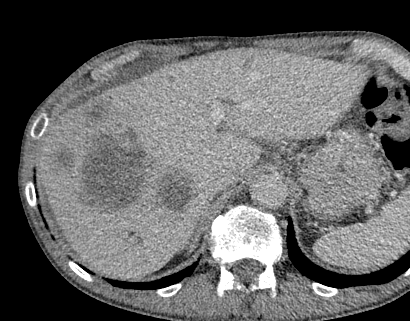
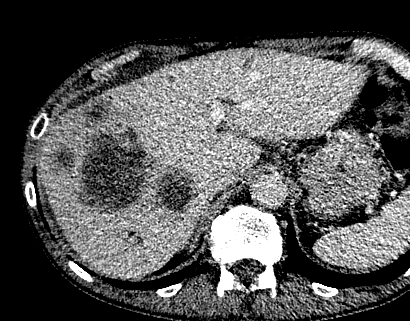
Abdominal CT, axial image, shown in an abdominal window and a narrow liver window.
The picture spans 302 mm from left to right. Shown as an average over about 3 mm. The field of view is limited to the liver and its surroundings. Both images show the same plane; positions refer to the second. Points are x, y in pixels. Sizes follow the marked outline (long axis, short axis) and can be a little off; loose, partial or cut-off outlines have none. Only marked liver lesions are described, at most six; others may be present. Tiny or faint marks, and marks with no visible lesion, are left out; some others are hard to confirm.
{"findings": "One marked liver lesion appears as three separate parts on this slice. (1a) Hypoattenuating part, 85 x 52 mm, in the right liver lobe, at (114, 174). (1b) Round hypoattenuating part, 30 x 28 mm, mostly in the right hepatic lobe, at (175, 190). (1c) Round hypoattenuating part, 18 x 16 mm, in the right liver lobe, at (63, 159).", "appearance": "Part 1a's attenuation is about 35 HU; the adjacent liver is about 80 HU."}